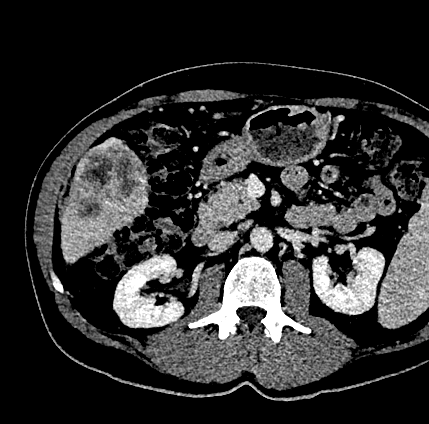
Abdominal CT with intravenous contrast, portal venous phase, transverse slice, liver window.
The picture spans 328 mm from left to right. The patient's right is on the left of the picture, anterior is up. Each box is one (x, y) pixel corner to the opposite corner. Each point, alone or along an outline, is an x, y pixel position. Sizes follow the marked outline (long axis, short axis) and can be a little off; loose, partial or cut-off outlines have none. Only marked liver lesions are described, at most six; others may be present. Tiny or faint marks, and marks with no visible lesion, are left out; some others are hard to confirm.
Description: There is a large hypoattenuating mass lesion in the right liver lobe. It is larger on the slices above. It is hypoattenuating to the liver parenchyma by about 30 HU (55 versus 85 HU). It enhances only in part, measuring from about 25 to 85 HU. Its outline is notched, as when neighboring lesions touch. Location on the image: (111, 174).
Impression: Large hypoattenuating mass lesion in the right liver lobe.